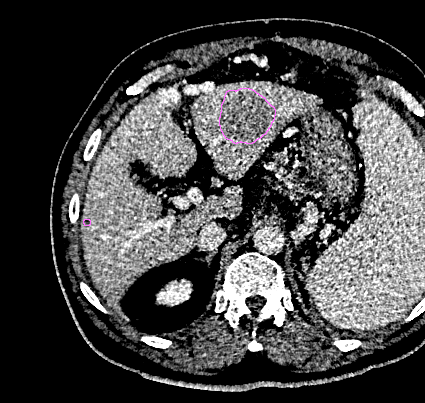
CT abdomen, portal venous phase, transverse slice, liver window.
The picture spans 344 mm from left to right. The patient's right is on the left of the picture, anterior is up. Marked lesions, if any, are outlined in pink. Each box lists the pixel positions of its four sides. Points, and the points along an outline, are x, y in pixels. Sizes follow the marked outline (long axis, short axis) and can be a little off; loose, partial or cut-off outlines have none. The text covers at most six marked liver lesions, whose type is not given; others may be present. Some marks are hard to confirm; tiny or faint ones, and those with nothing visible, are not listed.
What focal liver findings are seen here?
Two marked liver lesions are seen on this slice. (1) 4.6 x 4.4 cm rounded hypoattenuating mass lesion in the left lobe, at (246, 116). (2) 0.5 cm hypoattenuating focal lesion in the right liver lobe, at (87, 222). Lesion 2 is too small to characterize.
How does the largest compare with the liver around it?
Lesion 1 measures about 80 HU against about 100 HU in the liver around it.